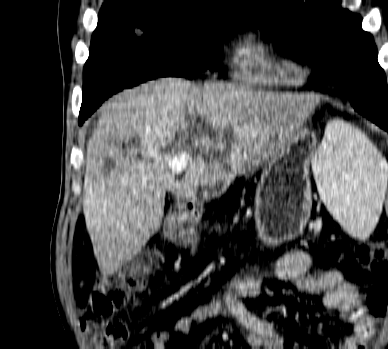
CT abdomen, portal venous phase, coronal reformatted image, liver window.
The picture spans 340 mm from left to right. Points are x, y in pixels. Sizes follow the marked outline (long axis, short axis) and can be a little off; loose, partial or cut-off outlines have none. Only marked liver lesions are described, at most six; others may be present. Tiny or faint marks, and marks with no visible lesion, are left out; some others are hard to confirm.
Description: There are four marked areas on this plane; they are parts of two liver lesions. (1a) Poorly enhancing, hypoattenuating part mainly in the left lobe, 66 by 48 mm overall, at (198, 139). (1b) Lobulated hypoattenuating, poorly enhancing part mostly in the right hepatic lobe, at (129, 145). (2) Lobulated poorly enhancing, hypoattenuating focal lesion, in the left lobe, abutting the liver capsule, at (207, 191). (1c) 16 by 13 mm poorly enhancing, hypoattenuating part in the right liver lobe, at (107, 164). Part 1a measures about 45 HU against about 85 HU in the liver around it. It may consist of adjoining lesions.
Impression: Multiple liver lesions in both lobes, up to 6.6 cm here. All are hypoattenuating to the liver.